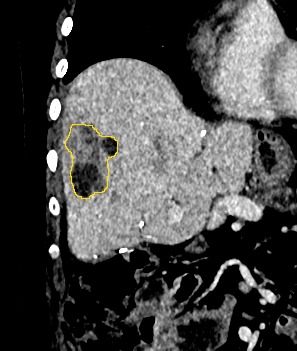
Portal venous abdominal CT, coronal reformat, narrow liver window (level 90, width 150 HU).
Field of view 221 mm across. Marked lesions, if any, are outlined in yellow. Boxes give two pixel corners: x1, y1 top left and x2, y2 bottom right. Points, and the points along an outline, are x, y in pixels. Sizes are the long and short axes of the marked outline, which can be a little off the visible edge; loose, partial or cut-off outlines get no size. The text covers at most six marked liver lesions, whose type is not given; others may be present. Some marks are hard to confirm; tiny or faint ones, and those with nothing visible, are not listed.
There is a hypoattenuating mass lesion in the right hepatic lobe, measuring about 55 by 36 mm overall. It is hypoattenuating to the liver parenchyma by about 40 HU (65 versus 105 HU). It enhances only in part, measuring from about 25 to 95 HU. Its outline is notched, as when neighboring lesions touch.